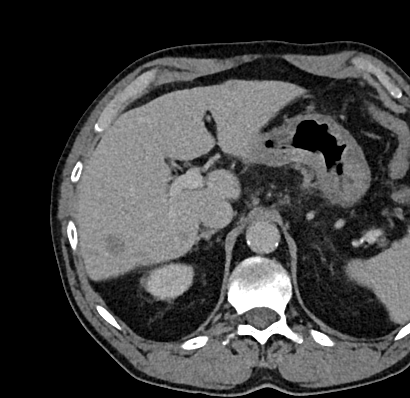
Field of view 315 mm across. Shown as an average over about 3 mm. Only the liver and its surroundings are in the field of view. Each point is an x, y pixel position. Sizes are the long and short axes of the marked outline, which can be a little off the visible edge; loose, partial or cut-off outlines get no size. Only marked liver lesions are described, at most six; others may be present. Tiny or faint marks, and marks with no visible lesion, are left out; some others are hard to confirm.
CT abdomen, axial slice, soft-tissue window.
Description: Two focal liver lesions are marked on this slice. (1) 1.8 x 1.4 cm hypoattenuating focal lesion in the right liver lobe, at (115, 245). (2) Hypoattenuating focal lesion, 0.7 cm, in the right liver lobe, at (183, 236). At this size, lesion 2 is too small to characterize. Lesion 1's attenuation is about 55 HU; the adjacent liver is about 85 HU.
IMPRESSION: Two liver lesions in the right lobe, the largest 1.8 cm on this slice.